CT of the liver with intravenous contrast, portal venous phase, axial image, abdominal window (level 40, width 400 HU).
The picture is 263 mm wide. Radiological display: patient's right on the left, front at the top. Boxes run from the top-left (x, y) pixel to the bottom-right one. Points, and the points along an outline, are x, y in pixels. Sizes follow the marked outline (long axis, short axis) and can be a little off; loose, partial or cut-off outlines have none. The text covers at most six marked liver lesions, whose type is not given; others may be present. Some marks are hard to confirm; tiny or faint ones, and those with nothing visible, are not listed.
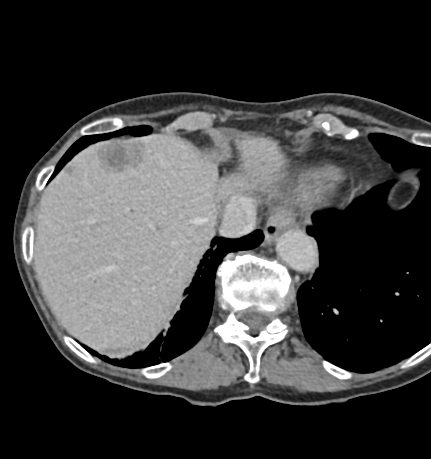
On this image: Two marked liver lesions are seen on this slice. (1) 2.8 x 1.7 cm ovoid poorly enhancing, hypoattenuating lesion in the right hepatic lobe, outline 127,142 141,143 143,147 141,161 137,165 129,166 123,170 111,170 105,168 99,159 99,149 108,144. (2) Hypoattenuating lesion, in the right hepatic lobe, at (70, 169). Lesion 1's attenuation is about 60 HU; the adjacent liver is about 110 HU.
Impression: Two liver lesions in the right lobe, the largest 2.8 cm on this slice.